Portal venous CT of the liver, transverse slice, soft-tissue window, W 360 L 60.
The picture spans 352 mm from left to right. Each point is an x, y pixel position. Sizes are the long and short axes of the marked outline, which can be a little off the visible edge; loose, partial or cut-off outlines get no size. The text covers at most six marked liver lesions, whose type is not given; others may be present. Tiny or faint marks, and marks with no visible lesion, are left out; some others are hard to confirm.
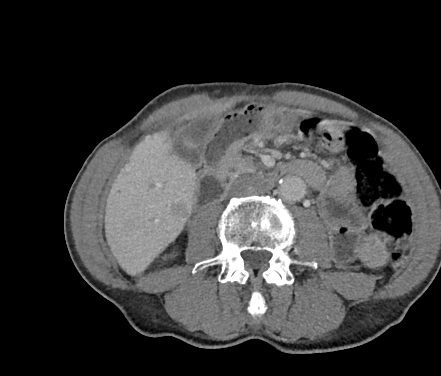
There is a rounded hypoattenuating lesion in the right hepatic lobe, measuring about 1.5 x 1.2 cm. Its attenuation is about 75 HU; the adjacent liver is about 100 HU.